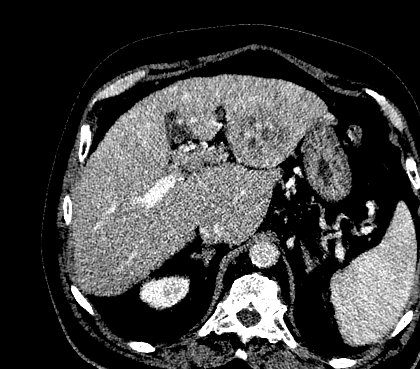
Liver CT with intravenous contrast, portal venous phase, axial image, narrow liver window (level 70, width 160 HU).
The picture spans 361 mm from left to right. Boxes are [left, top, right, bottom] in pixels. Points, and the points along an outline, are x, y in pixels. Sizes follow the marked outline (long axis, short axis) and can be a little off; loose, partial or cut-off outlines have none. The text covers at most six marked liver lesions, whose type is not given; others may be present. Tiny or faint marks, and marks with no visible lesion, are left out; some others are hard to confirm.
On this image: A faintly hypoattenuating mass is seen in the left hepatic lobe; it measures about 5.0 x 4.4 cm on this slice. It is hypoattenuating to the liver parenchyma by about 15 HU (70 versus 85 HU). Location on the image: [235, 103, 290, 156].
Impression: Faintly hypoattenuating mass in the left hepatic lobe, 5.0 cm on this slice.